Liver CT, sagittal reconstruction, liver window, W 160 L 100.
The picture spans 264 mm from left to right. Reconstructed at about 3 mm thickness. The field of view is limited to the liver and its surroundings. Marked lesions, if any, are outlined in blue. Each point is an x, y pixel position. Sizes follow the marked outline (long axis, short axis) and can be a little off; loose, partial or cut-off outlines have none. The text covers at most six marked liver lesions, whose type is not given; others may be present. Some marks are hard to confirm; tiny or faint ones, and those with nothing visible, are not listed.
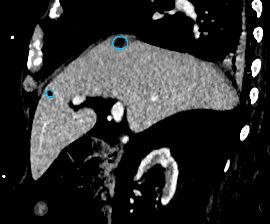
- Findings: This plane shows two marked liver lesions. (1) 14 x 11 mm hypoattenuating lesion in the right hepatic lobe, at (120, 42). (2) 7 mm hypoattenuating lesion in the liver, at (49, 92). Lesion 2 is too small to characterize.
- Appearance: Lesion 1 measures about 15 HU against about 110 HU in the liver around it.
- Impression: Multiple liver lesions, up to 1.4 cm here.